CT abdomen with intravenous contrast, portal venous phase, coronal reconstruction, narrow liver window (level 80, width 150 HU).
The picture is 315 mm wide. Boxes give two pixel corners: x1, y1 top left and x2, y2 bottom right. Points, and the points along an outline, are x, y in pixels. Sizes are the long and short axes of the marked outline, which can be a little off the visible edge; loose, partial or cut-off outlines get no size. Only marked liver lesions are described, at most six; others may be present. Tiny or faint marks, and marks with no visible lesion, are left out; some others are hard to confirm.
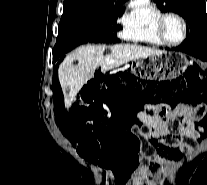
Findings: Three marked liver lesions are seen on this plane. (1) 14 x 10 mm ovoid poorly enhancing, hypoattenuating focal lesion in the left lobe, within x1=103 y1=49 x2=111 y2=55. (2) Hypoattenuating focal lesion, in the right hepatic lobe, at (68, 89). (3) Poorly enhancing, hypoattenuating lesion, 10 x 9 mm, in the liver, within x1=72 y1=60 x2=77 y2=65. Lesion 1 measures about 50 HU against about 120 HU in the liver around it. It is well defined.
Conclusion: Multiple liver lesions in both lobes. All are hypoattenuating to the liver.